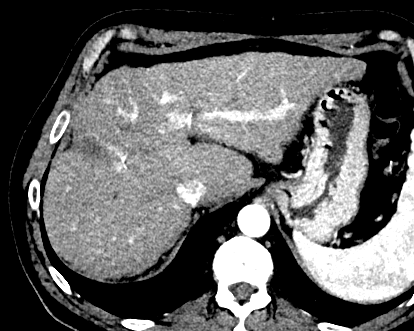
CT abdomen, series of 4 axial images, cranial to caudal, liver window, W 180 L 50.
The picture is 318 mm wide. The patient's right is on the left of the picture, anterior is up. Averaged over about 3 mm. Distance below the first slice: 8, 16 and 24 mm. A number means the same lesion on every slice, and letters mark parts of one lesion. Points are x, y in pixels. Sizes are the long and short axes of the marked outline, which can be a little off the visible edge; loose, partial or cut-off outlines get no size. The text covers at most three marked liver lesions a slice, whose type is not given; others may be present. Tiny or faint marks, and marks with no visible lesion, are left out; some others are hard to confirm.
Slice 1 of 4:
(1) There is a hypoattenuating focal lesion in the right hepatic lobe. It is larger on the slices below. It measures about 35 HU against about 60 HU in the liver around it. Position: (90, 146).
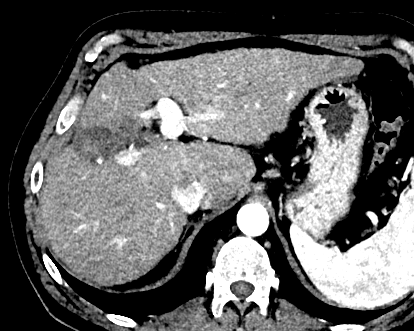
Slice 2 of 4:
(1) There is a hypoattenuating lesion in the right liver lobe. It measures about 35 HU against about 60 HU in the liver around it. It lies at (95, 143).
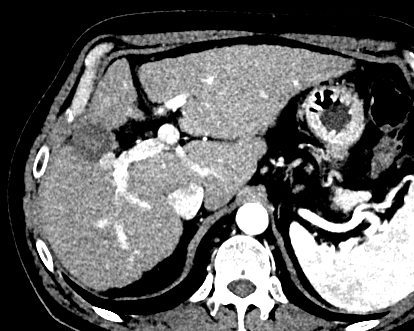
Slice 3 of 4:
(1) Round hypoattenuating lesion in the right lobe, about 35 x 32 mm. Its attenuation is about 35 HU; the adjacent liver is about 60 HU.
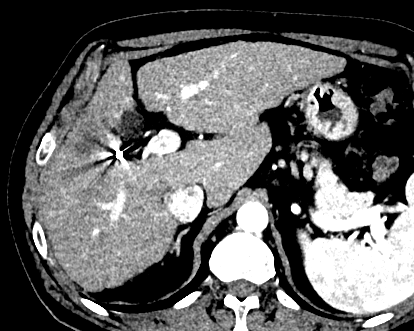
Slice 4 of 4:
(1) This slice shows an oval hypoattenuating lesion in the right liver lobe, about 28 x 21 mm. It is hypoattenuating to the liver parenchyma by about 25 HU (35 versus 60 HU). Location on the image: (90, 139).
Impression: One marked liver lesion is seen on these slices in the right lobe.